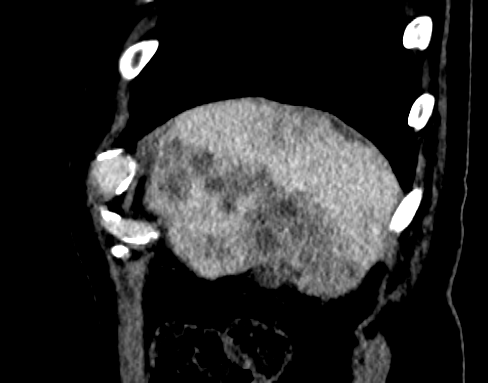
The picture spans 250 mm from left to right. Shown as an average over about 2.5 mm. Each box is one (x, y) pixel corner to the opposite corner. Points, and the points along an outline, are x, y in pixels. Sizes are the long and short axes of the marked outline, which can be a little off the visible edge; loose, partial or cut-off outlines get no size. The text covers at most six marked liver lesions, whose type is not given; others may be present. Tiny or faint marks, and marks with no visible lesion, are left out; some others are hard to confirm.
CT of the liver, portal venous phase, sagittal reformatted image, liver window, W 160 L 80.
- Findings: A large hypoattenuating lesion is seen in the right hepatic lobe.
- Appearance: Its attenuation is about 70 HU; the adjacent liver is about 100 HU. Its outline is notched, as when neighboring lesions touch.
- Position: (282, 231).
- Impression: Large hypoattenuating lesion in the right hepatic lobe on this plane.